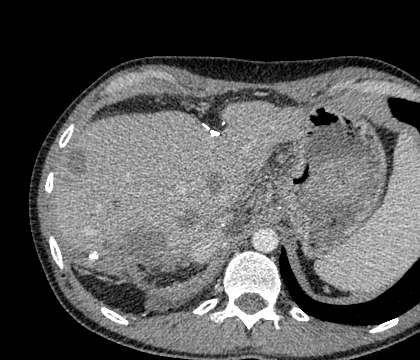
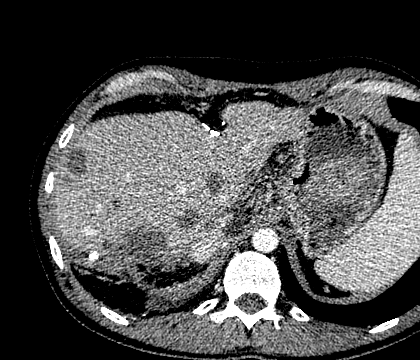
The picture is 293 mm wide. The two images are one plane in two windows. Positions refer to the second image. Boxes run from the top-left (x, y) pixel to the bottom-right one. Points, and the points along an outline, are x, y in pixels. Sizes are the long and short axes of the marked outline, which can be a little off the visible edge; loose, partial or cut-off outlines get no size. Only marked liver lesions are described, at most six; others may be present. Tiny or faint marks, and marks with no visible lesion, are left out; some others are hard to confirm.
CT abdomen, transverse slice, soft-tissue window, then liver window.
On this image: This slice shows six marked areas, which belong to five liver lesions. (1) Hypoattenuating lesion, 38 x 23 mm, in the right lobe, posteriorly, within (114, 231) to (166, 263). (2a) 19 x 16 mm hypoattenuating part in the right lobe, within (65, 149) to (86, 175). (3) 16 x 12 mm oval hypoattenuating focal lesion in the right hepatic lobe, within (178, 210) to (198, 228). (4) Round hypoattenuating focal lesion, 13 x 12 mm, in the liver, within (207, 174) to (224, 192). (5) 5 mm hypoattenuating lesion in the right liver lobe, within (112, 199) to (118, 205). (2b) Hypoattenuating part in the right lobe, at (67, 178). At this size, lesion 5 is too small to characterize. Lesion 1's attenuation is about 50 HU; the adjacent liver is about 80 HU.
Conclusion: Multiple liver lesions, up to 3.8 cm here. All are hypoattenuating to the liver.